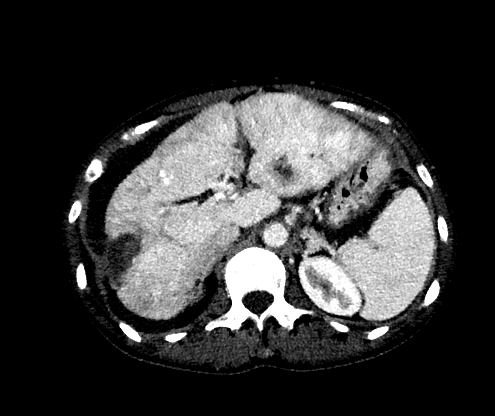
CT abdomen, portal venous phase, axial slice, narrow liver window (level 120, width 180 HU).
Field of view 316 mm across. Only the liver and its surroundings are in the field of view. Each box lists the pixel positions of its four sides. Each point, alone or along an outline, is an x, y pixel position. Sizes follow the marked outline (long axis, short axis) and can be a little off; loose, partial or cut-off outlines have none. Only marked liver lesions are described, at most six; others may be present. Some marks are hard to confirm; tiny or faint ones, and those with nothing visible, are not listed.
At least two marked liver lesions are seen on this slice. (1) Hypoattenuating lesion, 39 x 22 mm, in the right liver lobe, outline (133, 229) (139, 229) (142, 233) (142, 248) (133, 260) (131, 268) (122, 282) (120, 284) (115, 284) (110, 280) (103, 268) (102, 252) (105, 245) (111, 238). (2) 19 x 15 mm oval hypoattenuating lesion in the liver, outline (280, 156) (286, 157) (295, 173) (294, 180) (286, 185) (280, 184) (274, 178) (270, 170) (271, 162). Lesion 1 measures about 60 HU against about 155 HU in the liver around it.